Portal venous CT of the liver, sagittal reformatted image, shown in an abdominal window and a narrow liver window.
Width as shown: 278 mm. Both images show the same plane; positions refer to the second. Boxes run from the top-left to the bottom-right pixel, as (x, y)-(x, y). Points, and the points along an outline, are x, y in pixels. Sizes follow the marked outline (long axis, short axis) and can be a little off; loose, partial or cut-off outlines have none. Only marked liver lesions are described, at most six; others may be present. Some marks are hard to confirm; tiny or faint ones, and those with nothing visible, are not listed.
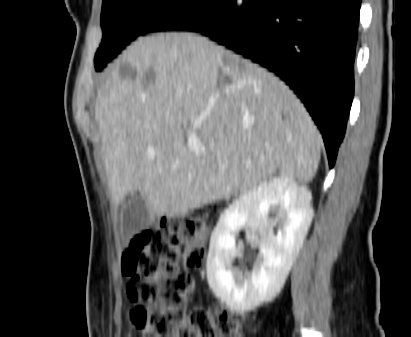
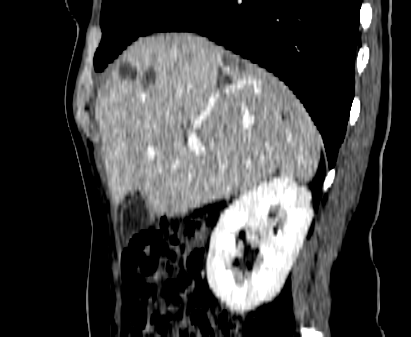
On this image: Three marked liver lesions are seen on this plane. (1) Hypoattenuating lesion in the right liver lobe, at (232, 64). This plane passes near its edge. (2) Poorly enhancing, hypoattenuating lesion, 15 by 12 mm, in the liver, within (119, 62)-(136, 79). (3) Hypoattenuating, poorly enhancing focal lesion in the liver, at (149, 77). Only its margin lies in this plane. Lesion 1 is hypoattenuating to the liver parenchyma by about 35 HU (80 versus 115 HU).
Conclusion: Three liver lesions on this plane. All are hypoattenuating to the liver.